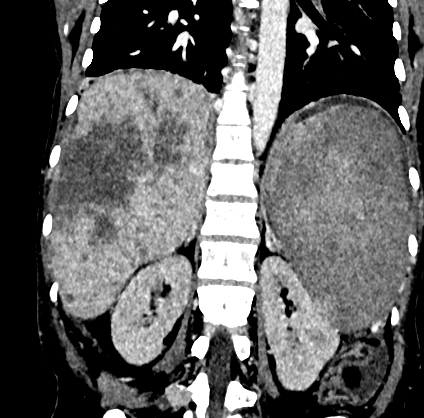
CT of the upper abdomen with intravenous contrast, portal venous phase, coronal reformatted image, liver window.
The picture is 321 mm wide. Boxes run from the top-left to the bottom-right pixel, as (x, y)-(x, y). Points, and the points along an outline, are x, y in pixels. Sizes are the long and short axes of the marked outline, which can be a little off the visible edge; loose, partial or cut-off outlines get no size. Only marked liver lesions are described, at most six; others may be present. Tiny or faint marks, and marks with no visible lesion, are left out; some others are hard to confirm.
Four marked liver lesions are seen on this plane. (1) Large hypoattenuating lesion in the right lobe, at (98, 174). (2) Hypoattenuating lesion, in the right lobe, at (48, 252). This plane passes near its edge. (3) 0.6 cm hypoattenuating lesion in the right hepatic lobe, within (174, 88)-(181, 95). (4) 0.7 cm hypoattenuating lesion in the right hepatic lobe, within (66, 294)-(73, 301). Lesion 4 is too small to characterize. Lesion 1's attenuation is about 50 HU; the adjacent liver is about 95 HU. It enhances only in part, measuring from about 30 to 85 HU. It could be a cluster of lesions or two adjacent lesions that have merged.